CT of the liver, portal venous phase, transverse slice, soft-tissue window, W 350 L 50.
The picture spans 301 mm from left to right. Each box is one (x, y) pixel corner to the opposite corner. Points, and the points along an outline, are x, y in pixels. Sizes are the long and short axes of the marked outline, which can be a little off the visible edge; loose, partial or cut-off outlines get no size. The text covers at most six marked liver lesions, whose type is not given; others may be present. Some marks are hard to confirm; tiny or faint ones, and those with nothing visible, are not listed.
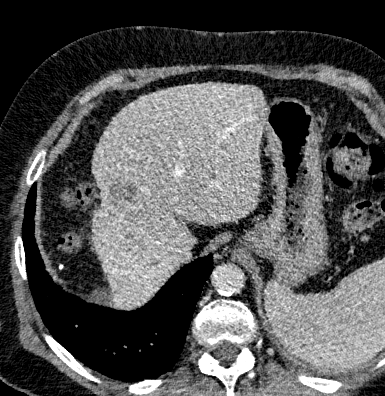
On this image: Two focal liver lesions are marked on this slice. (1) Round hypoattenuating lesion, 23 x 20 mm, in the liver, within (109, 181) to (136, 205). (2) 5 mm hypoattenuating lesion in the liver, within (152, 260) to (158, 264). Lesion 2 is too small to characterize. Lesion 1's attenuation is about 60 HU; the adjacent liver is about 105 HU. It is partially enhancing, ranging from about 15 to 100 HU.
IMPRESSION: Multiple liver lesions, up to 2.3 cm here.